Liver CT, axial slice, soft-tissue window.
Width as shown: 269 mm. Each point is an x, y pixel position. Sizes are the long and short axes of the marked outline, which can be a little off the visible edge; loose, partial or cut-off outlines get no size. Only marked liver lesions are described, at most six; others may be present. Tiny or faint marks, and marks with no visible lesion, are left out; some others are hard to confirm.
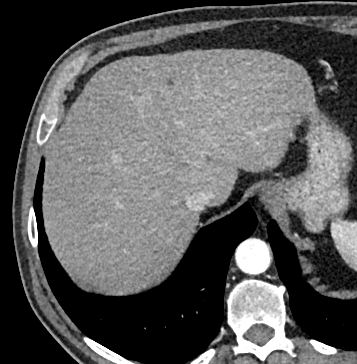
- Findings: Hypoattenuating focal lesion in the liver, about 4 mm. At this size it is too small to characterize.
- Position: It lies at (170, 82).
- Impression: Hypoattenuating focal lesion in the liver, up to 4 mm here.